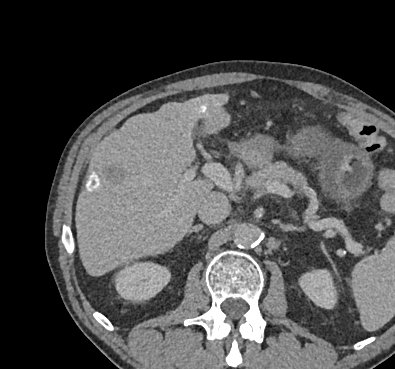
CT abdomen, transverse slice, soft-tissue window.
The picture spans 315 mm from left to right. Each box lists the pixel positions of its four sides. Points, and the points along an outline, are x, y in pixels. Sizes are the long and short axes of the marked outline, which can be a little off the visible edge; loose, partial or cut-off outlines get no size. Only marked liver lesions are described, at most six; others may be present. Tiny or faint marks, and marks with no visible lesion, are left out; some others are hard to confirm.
Findings: Two marked liver lesions are seen on this slice. (1) 2.0 x 1.5 cm oval hypoattenuating lesion in the right lobe, outline (108, 165) (118, 165) (124, 169) (126, 174) (122, 182) (111, 183) (103, 176) (102, 170). (2) Hyperattenuating lesion, in the right hepatic lobe, at (92, 183). Lesion 1 measures about 50 HU against about 80 HU in the liver around it.
Impression: Multiple liver lesions in the right lobe.